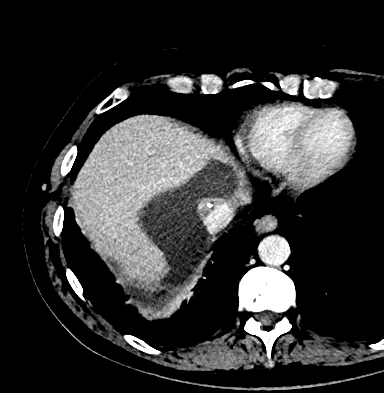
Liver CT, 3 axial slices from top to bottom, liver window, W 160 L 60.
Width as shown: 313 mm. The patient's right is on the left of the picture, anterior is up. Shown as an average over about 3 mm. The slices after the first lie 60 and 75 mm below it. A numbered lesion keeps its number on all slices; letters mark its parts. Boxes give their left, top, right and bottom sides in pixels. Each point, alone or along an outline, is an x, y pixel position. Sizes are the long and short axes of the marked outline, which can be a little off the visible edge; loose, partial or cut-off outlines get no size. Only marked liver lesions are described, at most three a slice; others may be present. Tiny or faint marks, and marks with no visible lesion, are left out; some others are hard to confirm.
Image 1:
No liver lesion is outlined on this slice. Liver attenuation is about 95 HU.
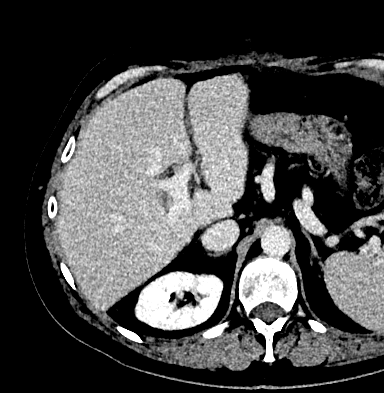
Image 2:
No liver lesion is outlined on this slice. Liver attenuation is about 90 HU.
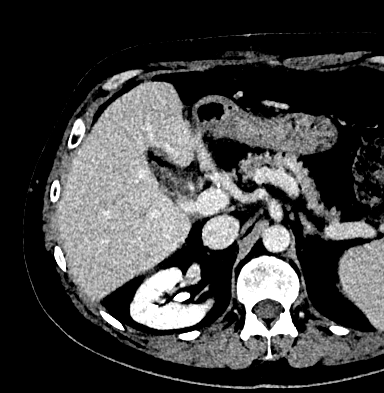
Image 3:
No marked lesion here. Liver attenuation is about 90 HU.
Summary: No focal liver lesion is marked in this scan.